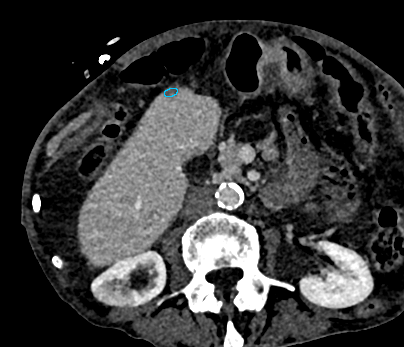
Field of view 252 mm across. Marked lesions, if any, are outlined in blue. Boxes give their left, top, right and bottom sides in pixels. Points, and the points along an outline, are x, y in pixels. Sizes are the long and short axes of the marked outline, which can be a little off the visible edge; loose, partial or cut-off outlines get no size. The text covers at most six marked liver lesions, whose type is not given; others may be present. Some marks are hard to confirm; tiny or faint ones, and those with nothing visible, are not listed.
Abdominal CT with intravenous contrast, portal venous phase, axial slice, narrow liver window (level 100, width 200 HU).
Hypoattenuating lesion in the liver, about 8 by 4 mm. It is too small to characterize.